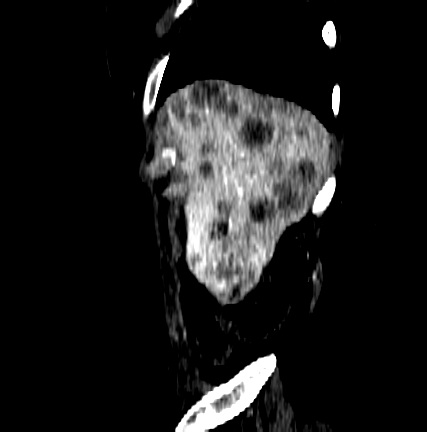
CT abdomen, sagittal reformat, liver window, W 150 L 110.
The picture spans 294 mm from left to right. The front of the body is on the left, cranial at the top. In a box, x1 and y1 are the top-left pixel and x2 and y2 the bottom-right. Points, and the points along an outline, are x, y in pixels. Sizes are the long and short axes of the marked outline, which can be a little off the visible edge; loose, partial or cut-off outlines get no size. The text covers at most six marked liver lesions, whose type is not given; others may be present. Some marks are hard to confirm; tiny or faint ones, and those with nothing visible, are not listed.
Description: This plane shows at least seven marked areas, which belong to at least six liver lesions. (1) Large hypoattenuating mass lesion in the right lobe, posteriorly, at (292, 191). (2a) Hypoattenuating part in the right hepatic lobe, subcapsular, at (209, 94). Only its margin lies in this plane. (3) Round hypoattenuating lesion, 2.5 x 2.3 cm, in the right hepatic lobe, outline 245,118 267,118 267,121 271,122 271,126 273,127 273,134 270,143 266,143 265,147 258,147 257,152 253,152 252,147 244,147 244,144 240,139 240,131. (2b) Hypoattenuating part in the right lobe, at (230, 281). Only its margin lies in this plane. (4) Hypoattenuating lesion, in the right hepatic lobe, at (223, 210). (5) Hypoattenuating lesion, 1.1 x 0.9 cm, in the right lobe, outline 202,161 209,161 209,165 212,166 212,174 201,174 200,166 202,165. Lesion 1 measures about 80 HU against about 125 HU in the liver around it. Its attenuation is heterogeneous, from about 50 to 110 HU. Its outline is notched, as when neighboring lesions touch.
Conclusion: Multiple liver lesions in the right lobe. All are hypoattenuating to the liver.